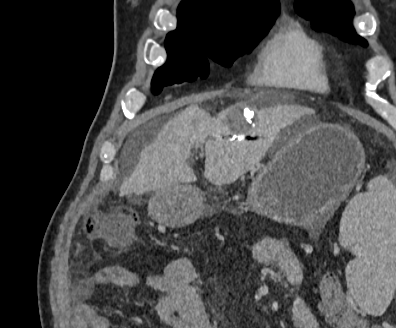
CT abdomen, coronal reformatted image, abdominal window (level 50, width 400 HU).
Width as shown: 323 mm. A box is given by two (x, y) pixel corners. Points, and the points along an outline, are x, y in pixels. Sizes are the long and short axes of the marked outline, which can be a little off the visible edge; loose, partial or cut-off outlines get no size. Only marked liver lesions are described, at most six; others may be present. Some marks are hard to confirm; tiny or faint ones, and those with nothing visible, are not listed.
- Findings: A round heterogeneous focal lesion is seen in the liver; it measures about 2.6 x 2.4 cm on this plane.
- Appearance: It contains markedly hyperattenuating material (over 1000 HU) at (248, 114).
- Position: Its edge follows (236, 105) (241, 105) (242, 107) (249, 108) (254, 111) (255, 119) (251, 128) (247, 133) (240, 134) (234, 133) (225, 124) (225, 119) (228, 111) (231, 108) (235, 107).
- Impression: Round heterogeneous focal lesion in the liver, 2.6 cm on this plane.